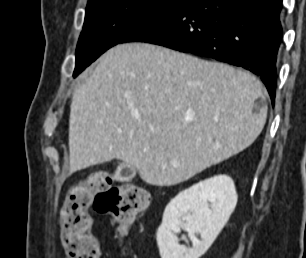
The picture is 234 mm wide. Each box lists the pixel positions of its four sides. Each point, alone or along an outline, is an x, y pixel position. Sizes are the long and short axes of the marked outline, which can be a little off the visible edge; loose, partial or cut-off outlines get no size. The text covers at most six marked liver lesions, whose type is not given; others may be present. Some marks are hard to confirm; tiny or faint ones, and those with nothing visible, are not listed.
CT of the liver, portal venous phase, sagittal reformat, soft-tissue window.
{"findings": "Hypoattenuating lesion in the right liver lobe, toward the back, about 14 by 9 mm.", "appearance": "It is hypoattenuating to the liver parenchyma by about 85 HU (20 versus 105 HU). It is well circumscribed.", "position": "(258, 97) (263, 98) (265, 104) (258, 113) (253, 113) (252, 107) (254, 101).", "impression": "Hypoattenuating lesion, 1.4 cm, in the right liver lobe."}